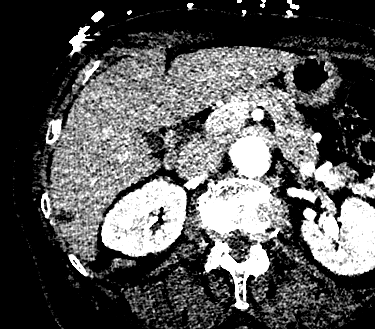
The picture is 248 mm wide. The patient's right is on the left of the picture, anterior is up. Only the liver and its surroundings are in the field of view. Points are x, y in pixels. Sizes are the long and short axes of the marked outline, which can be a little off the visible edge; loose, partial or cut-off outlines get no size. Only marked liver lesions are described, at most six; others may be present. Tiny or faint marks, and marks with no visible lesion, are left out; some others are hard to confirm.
Liver CT, axial slice, liver window.
An oval hypoattenuating lesion is seen in the right liver lobe; it measures about 12 by 8 mm on this slice. Its attenuation is about 25 HU; the adjacent liver is about 100 HU. It is well defined. Location on the image: (63, 216).